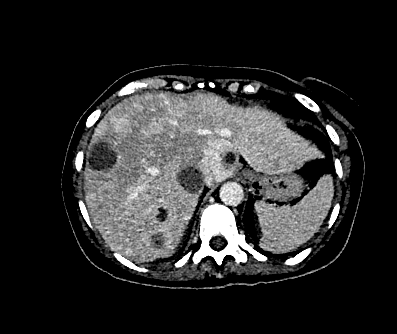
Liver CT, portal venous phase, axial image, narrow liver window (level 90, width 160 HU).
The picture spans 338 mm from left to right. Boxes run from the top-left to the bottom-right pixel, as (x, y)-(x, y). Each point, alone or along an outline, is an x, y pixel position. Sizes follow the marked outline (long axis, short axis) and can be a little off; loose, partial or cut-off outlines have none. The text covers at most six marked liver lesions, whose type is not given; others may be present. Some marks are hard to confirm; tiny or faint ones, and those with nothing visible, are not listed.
Five marked liver lesions are seen on this slice. (1) Poorly enhancing, hypoattenuating focal lesion, 2.6 x 2.5 cm, in the right lobe, within (87, 141)-(116, 170). (2) Rounded poorly enhancing, hypoattenuating lesion, 2.4 x 2.1 cm, in the liver, within (177, 166)-(203, 192). (3) Poorly enhancing, hypoattenuating focal lesion, 1.6 x 1.4 cm, in the liver, within (221, 152)-(237, 169). (4) 1.2 x 1.1 cm rounded poorly enhancing, hypoattenuating focal lesion in the right lobe, posteriorly, within (152, 234)-(164, 247). (5) Hypoattenuating lesion in the right liver lobe, posteriorly, at (162, 214). It is larger on the slices below. Lesion 1's attenuation is about 40 HU; the adjacent liver is about 90 HU.